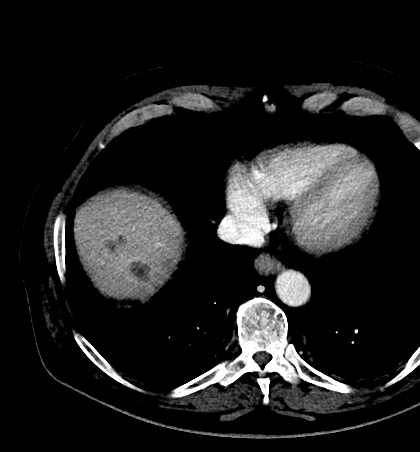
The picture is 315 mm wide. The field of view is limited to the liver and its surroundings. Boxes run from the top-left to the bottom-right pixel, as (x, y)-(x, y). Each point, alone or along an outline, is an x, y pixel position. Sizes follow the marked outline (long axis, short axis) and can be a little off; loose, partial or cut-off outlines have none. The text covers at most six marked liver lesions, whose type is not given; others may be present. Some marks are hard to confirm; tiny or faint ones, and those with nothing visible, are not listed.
Portal venous CT of the liver, transverse slice, liver window.
On this image: Two focal liver lesions are marked on this slice. (1) 17 by 13 mm poorly enhancing, hypoattenuating lesion in the right lobe, within (130, 262)-(149, 280). (2) Oval hypoattenuating focal lesion, 16 by 9 mm, in the right hepatic lobe, within (106, 236)-(125, 251). Lesion 1's attenuation is about 60 HU; the adjacent liver is about 100 HU.
Summary: Multiple liver lesions in the right lobe, up to 1.7 cm here.